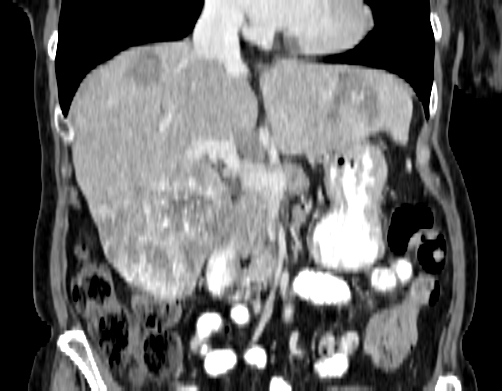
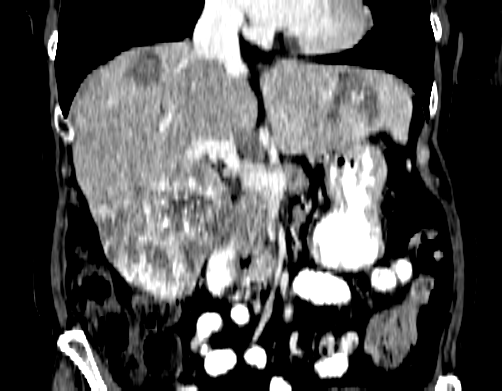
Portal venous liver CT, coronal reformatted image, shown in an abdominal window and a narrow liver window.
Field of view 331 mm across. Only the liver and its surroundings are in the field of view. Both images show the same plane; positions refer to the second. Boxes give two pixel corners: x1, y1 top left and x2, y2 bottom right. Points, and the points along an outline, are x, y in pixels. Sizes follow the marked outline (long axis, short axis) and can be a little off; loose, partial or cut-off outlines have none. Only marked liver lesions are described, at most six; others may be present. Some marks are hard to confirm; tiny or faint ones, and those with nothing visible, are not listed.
This plane shows at least three marked liver lesions. (1) Lobulated heterogeneously enhancing mass lesion, 94 x 86 mm overall, mostly in the right hepatic lobe, subcapsular, outline 185,164 199,164 217,190 235,204 234,222 229,240 204,254 192,290 185,290 183,299 152,299 150,290 129,285 119,264 108,258 95,214 102,200 129,209 136,199 136,186 159,191 173,168. (2) Lobulated hypoattenuating mass, in the left liver lobe, at (353, 95). (3) Rounded hypoattenuating lesion, 27 x 26 mm, in the liver, outline 132,50 154,50 154,54 158,55 161,64 159,81 154,81 153,85 136,85 135,81 128,81 128,77 124,76 125,64 127,55 131,55. Lesion 1 ranges from about 75 to 185 HU. It may consist of adjoining lesions.